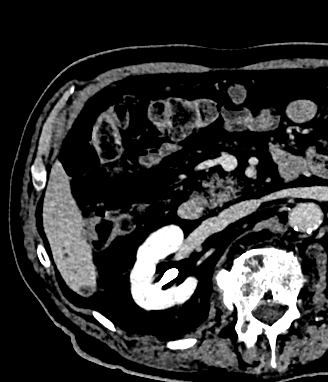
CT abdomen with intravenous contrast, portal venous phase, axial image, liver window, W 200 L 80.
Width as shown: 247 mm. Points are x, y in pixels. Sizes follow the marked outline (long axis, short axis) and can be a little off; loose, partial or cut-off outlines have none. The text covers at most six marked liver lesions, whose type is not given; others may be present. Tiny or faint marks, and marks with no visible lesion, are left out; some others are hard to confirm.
On this image: This slice shows a hypoattenuating lesion in the right liver lobe, posteriorly. This slice passes near its lower end. It lies at (85, 290).
Conclusion: Hypoattenuating lesion in the right liver lobe on this slice.